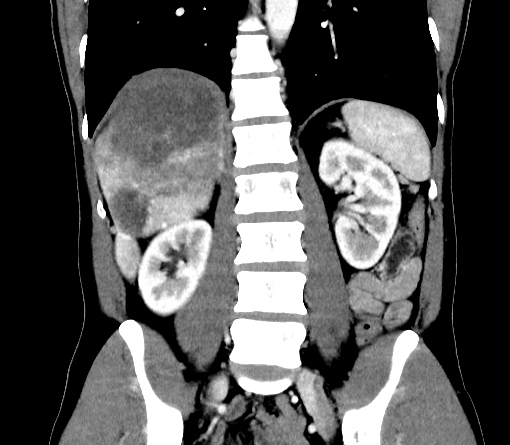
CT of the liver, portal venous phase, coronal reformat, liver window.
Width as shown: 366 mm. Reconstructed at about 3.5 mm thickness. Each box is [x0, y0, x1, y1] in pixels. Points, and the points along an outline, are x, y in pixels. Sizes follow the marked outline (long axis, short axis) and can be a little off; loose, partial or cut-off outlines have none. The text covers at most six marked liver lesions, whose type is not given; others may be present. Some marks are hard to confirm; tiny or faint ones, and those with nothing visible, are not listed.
- Findings: Two marked liver lesions are seen on this plane. (1) Large poorly enhancing, hypoattenuating lesion, in the right lobe, at (160, 114). Only its margin lies in this plane. (2) Poorly enhancing, hypoattenuating lesion, 35 by 28 mm, in the right liver lobe, outline 123,187 131,187 132,189 138,190 145,194 149,199 148,218 143,229 138,233 127,233 122,231 118,227 114,218 111,208 111,199 112,196.
- Appearance: Lesion 1 measures about 50 HU against about 80 HU in the liver around it.
- Impression: Multiple liver lesions in the right lobe.